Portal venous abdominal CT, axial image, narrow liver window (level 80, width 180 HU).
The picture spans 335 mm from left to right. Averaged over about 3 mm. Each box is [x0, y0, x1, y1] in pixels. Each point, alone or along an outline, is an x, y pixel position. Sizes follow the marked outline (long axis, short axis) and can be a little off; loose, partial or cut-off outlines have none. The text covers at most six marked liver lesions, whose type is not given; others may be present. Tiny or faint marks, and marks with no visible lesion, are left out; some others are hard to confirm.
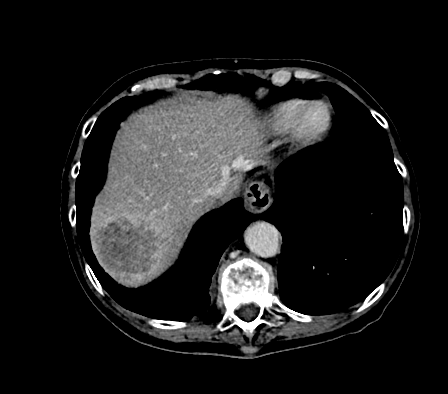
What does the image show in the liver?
Round hypoattenuating mass in the right liver lobe, subcapsular, about 4.9 x 4.3 cm.
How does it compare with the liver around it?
It is hypoattenuating to the liver parenchyma by about 20 HU (70 versus 90 HU).
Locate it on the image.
Location on the image: [94, 216, 153, 276].